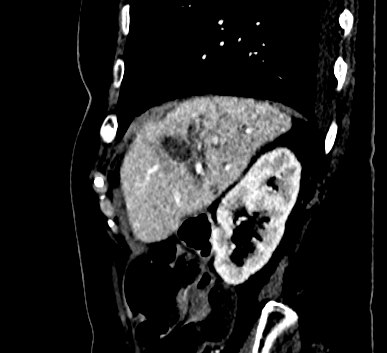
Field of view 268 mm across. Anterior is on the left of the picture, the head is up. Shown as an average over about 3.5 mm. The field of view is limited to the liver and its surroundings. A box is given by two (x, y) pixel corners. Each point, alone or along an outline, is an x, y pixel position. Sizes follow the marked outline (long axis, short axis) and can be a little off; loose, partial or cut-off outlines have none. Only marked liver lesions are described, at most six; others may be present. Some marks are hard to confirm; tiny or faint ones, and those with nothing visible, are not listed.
Portal venous CT of the liver, sagittal reformatted image, liver window, W 150 L 90.
{"findings": "This plane shows an oval hypoattenuating, poorly enhancing lesion in the right hepatic lobe, about 2.6 x 1.6 cm.", "appearance": "It measures about 45 HU against about 105 HU in the liver around it.", "position": "(160, 137)-(194, 162).", "impression": "Oval hypoattenuating, poorly enhancing lesion in the right hepatic lobe, 2.6 cm on this plane."}